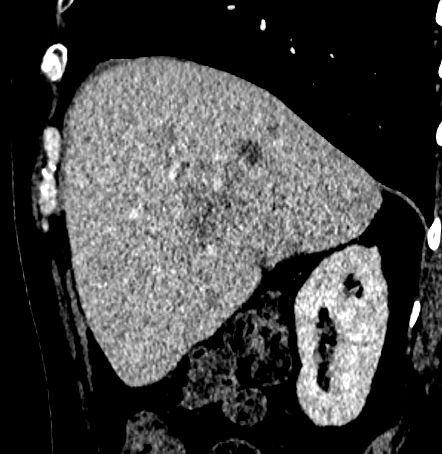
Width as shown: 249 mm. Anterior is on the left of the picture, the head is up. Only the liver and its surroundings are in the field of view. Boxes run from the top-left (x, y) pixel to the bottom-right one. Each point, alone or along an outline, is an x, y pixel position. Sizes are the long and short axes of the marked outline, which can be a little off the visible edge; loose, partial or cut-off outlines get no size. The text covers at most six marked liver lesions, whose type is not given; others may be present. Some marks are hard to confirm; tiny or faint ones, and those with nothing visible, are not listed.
Abdominal CT, sagittal reconstruction, narrow liver window (level 80, width 160 HU).
- Findings: There are three marked areas on this plane; they are parts of two liver lesions. (1a) Large hypoattenuating part, in the right lobe, at (214, 210). (1b) Hypoattenuating part in the right liver lobe, at (202, 164). (2) Hypoattenuating focal lesion in the right lobe, at (273, 128).
- Appearance: Part 1a measures about 75 HU against about 95 HU in the liver around it. It is heterogeneous, ranging from about 40 to 100 HU. It may consist of adjoining lesions.
- Impression: Multiple liver lesions in the right lobe. All are hypoattenuating to the liver.